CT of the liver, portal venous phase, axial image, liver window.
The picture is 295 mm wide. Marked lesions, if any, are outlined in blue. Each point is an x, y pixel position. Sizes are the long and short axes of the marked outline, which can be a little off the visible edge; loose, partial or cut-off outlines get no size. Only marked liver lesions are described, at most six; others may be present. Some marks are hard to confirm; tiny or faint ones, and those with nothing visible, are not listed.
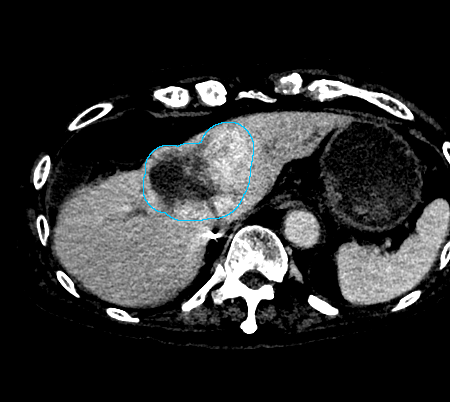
This slice shows an ovoid mass with heterogeneous enhancement in the liver, subcapsular, about 80 by 56 mm. It is partially enhancing, ranging from about 35 to 185 HU.